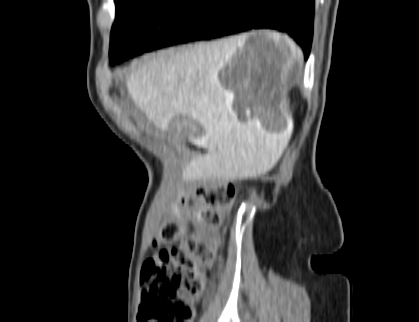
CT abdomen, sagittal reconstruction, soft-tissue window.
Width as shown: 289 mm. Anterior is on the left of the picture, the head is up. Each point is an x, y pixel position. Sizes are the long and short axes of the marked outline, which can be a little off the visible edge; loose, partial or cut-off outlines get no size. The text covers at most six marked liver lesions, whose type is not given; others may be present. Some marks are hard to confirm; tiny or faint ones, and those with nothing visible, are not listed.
On this image: This plane shows two marked liver lesions. (1) Hypoattenuating mass, 72 by 56 mm, in the right liver lobe, subcapsular, at (258, 76). (2) Hypoattenuating lesion, in the right hepatic lobe, at (180, 128). This plane passes near its edge. Lesion 1 is hypoattenuating to the liver parenchyma by about 100 HU (50 versus 150 HU). Its attenuation is heterogeneous, from about 25 to 95 HU.
Summary: Multiple liver lesions in the right lobe, up to 7.2 cm here.